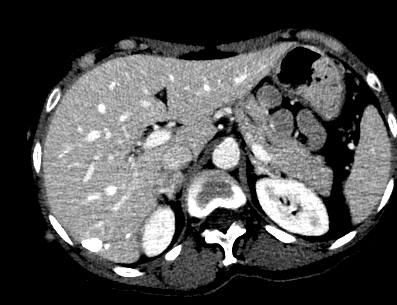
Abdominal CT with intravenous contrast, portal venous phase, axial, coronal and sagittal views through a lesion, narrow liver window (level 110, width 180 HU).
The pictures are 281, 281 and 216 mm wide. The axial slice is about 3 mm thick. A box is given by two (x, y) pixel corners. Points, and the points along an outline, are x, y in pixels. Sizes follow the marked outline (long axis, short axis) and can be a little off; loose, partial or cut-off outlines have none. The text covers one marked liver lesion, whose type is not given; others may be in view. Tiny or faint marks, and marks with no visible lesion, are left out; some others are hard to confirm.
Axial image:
A markedly hyperattenuating lesion is seen in the right liver lobe, posteriorly; it measures about 1.4 x 1.0 cm on this slice. It contains markedly hyperattenuating material (over 1000 HU) at (95, 244). Its edge follows (92, 237) (98, 238) (101, 241) (101, 247) (97, 250) (89, 251) (84, 248) (83, 241).
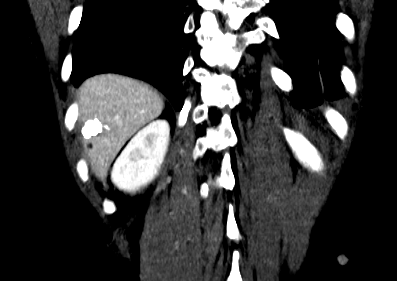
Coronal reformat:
1.6 x 1.3 cm. Its edge follows (87, 120) (98, 121) (102, 127) (100, 133) (92, 137) (84, 137) (82, 135) (82, 130).
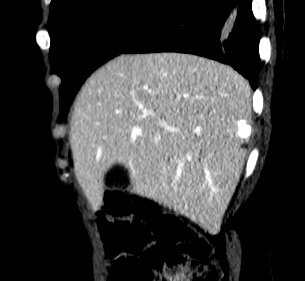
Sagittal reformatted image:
1.3 x 1.0 cm. Its edge follows (240, 120) (246, 121) (251, 127) (250, 133) (247, 137) (239, 136) (238, 126).
Summary: The lesion is 1.5 x 1.1 x 1.3 cm in extent (transverse x anteroposterior x craniocaudal), about 1 mL.